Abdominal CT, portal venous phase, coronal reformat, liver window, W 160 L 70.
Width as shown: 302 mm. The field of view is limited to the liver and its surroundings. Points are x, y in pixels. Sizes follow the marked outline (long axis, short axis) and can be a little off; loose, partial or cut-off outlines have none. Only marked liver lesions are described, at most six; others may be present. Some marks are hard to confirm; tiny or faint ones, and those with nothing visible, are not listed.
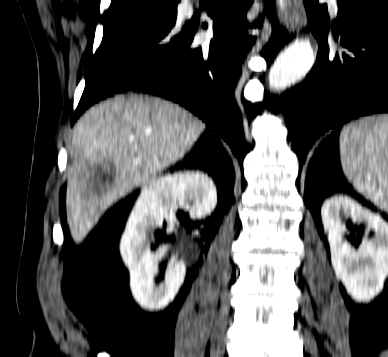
There is a rounded hypoattenuating lesion in the right lobe, measuring about 3.6 x 3.4 cm. It measures about 60 HU against about 90 HU in the liver around it.